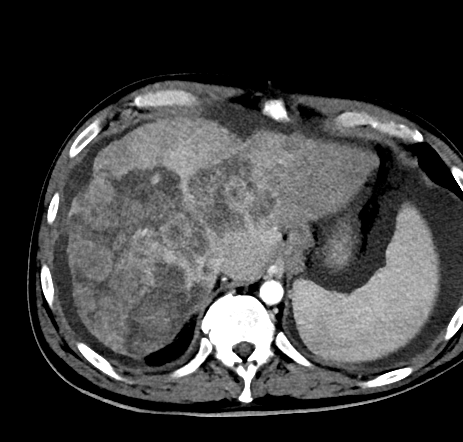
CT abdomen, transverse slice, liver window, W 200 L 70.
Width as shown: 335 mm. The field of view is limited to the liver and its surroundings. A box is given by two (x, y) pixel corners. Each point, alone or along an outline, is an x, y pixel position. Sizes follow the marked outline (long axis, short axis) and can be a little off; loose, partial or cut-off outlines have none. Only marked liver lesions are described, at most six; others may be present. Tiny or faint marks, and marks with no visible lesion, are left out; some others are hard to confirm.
Findings: A large hypoattenuating lesion is seen in the liver. Its attenuation is about 55 HU; the adjacent liver is about 80 HU. It could be a cluster of lesions or two adjacent lesions that have merged. It lies at (126, 310).
Impression: Large hypoattenuating lesion in the liver.